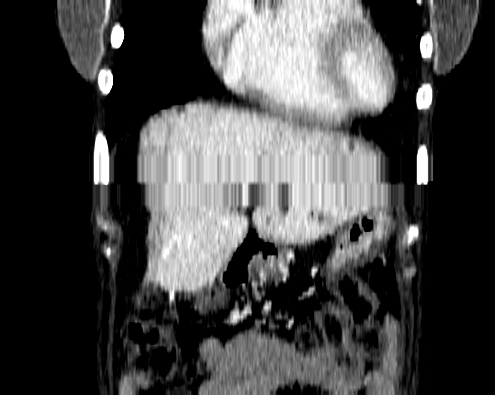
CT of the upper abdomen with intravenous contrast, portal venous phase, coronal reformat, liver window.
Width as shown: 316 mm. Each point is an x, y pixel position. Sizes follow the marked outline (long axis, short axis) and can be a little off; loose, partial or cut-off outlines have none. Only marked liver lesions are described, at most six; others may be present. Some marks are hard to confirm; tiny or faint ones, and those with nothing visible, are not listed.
Three focal liver lesions are marked on this plane. (1) 2.2 x 0.6 cm hypoattenuating lesion in the liver, at (283, 187). (2) Hypoattenuating focal lesion in the left hepatic lobe, at (324, 220). (3) Hypoattenuating focal lesion, 0.4 cm, in the liver, at (179, 109). At this size, lesion 3 is too small to characterize. Lesion 1's attenuation is about 90 HU; the adjacent liver is about 175 HU. It is well defined.